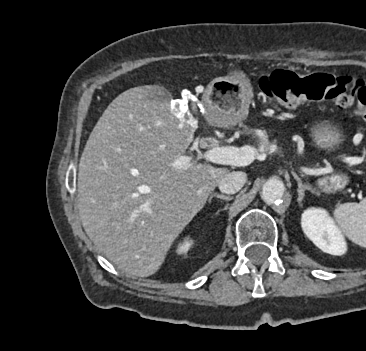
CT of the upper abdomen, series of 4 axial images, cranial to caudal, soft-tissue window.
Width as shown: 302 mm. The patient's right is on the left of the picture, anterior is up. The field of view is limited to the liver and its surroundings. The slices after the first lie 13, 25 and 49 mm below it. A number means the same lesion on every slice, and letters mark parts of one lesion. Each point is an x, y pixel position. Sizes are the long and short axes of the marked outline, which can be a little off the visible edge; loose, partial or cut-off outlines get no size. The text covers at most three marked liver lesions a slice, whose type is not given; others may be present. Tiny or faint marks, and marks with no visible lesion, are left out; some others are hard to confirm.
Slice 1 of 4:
(1) There is an ovoid hypoattenuating lesion in the liver, subcapsular, measuring about 2.0 x 1.1 cm. It is hypoattenuating to the liver parenchyma by about 40 HU (30 versus 70 HU). It lies at (155, 94).
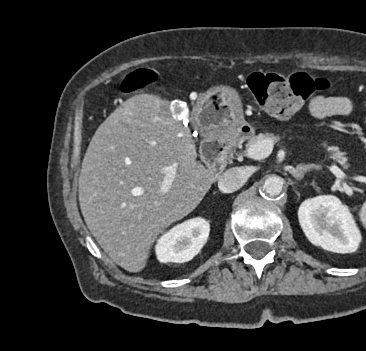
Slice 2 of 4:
(2) Lobulated hyperattenuating lesion in the liver, subcapsular, about 2.5 x 1.5 cm overall. It measures about 105 HU against about 75 HU in the liver around it. It may consist of adjoining lesions.
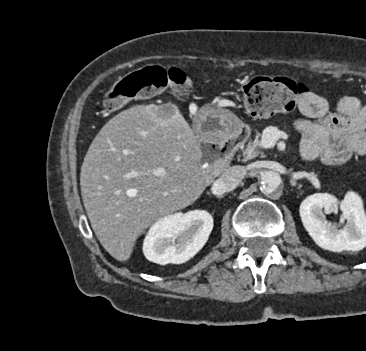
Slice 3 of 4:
(2) Hypoattenuating lesion in the liver, abutting the liver capsule, about 1.4 x 1.2 cm. It is hypoattenuating to the liver parenchyma by about 45 HU (45 versus 90 HU). Location on the image: (167, 110).
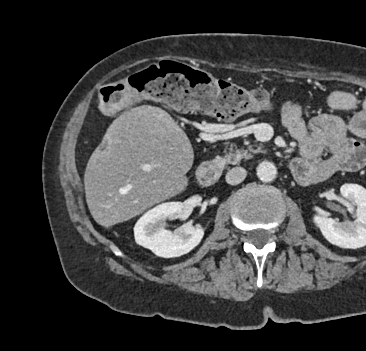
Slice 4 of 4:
(3) Hypoattenuating lesion in the right liver lobe, subcapsular, about 0.7 x 0.5 cm. At this size it is too small to characterize. Location on the image: (103, 146).
Summary: These slices show three marked liver lesions.